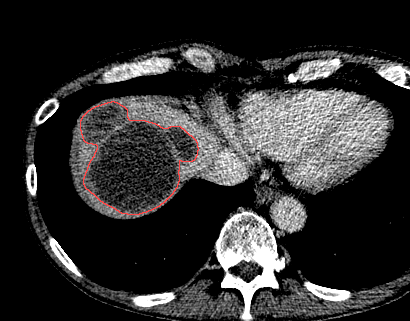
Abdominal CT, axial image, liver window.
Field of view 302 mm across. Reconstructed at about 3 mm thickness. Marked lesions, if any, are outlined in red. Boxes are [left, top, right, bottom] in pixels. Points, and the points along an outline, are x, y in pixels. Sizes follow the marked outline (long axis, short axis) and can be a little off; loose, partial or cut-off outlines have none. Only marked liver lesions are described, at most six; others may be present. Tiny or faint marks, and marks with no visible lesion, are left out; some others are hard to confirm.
Hypoattenuating lesion mainly in the right lobe, about 8.8 x 7.0 cm. It is hypoattenuating to the liver parenchyma by about 55 HU (20 versus 75 HU).